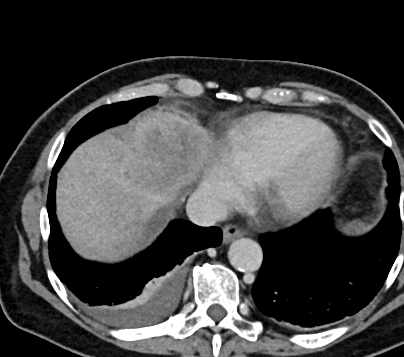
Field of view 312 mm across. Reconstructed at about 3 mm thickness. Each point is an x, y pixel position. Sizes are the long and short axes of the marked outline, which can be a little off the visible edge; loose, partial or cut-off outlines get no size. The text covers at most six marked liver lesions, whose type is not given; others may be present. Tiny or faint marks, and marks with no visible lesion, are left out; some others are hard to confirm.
CT of the upper abdomen, axial slice, soft-tissue window.
One marked liver lesion appears as two separate parts on this slice. (1a) Large hypoattenuating part in the liver, at (171, 156). This slice passes near its upper end. (1b) Hypoattenuating part in the liver, at (127, 174). It is larger on the slices below. Part 1a measures about 60 HU against about 80 HU in the liver around it.